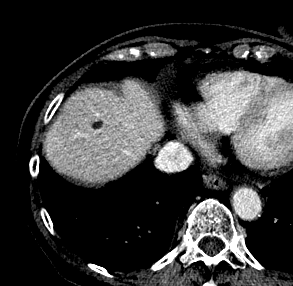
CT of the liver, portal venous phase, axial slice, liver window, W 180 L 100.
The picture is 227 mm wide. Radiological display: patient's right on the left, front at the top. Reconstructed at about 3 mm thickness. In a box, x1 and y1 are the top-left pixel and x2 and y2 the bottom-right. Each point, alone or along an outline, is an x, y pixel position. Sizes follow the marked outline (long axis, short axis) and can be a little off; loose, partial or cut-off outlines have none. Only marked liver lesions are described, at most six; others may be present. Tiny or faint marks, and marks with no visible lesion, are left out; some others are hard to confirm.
Findings: Hypoattenuating lesion in the right hepatic lobe, about 9 by 6 mm. At this size it is too small to characterize. It lies within x1=92 y1=120 x2=102 y2=128.
Impression: Hypoattenuating lesion, 9 mm, in the right hepatic lobe.